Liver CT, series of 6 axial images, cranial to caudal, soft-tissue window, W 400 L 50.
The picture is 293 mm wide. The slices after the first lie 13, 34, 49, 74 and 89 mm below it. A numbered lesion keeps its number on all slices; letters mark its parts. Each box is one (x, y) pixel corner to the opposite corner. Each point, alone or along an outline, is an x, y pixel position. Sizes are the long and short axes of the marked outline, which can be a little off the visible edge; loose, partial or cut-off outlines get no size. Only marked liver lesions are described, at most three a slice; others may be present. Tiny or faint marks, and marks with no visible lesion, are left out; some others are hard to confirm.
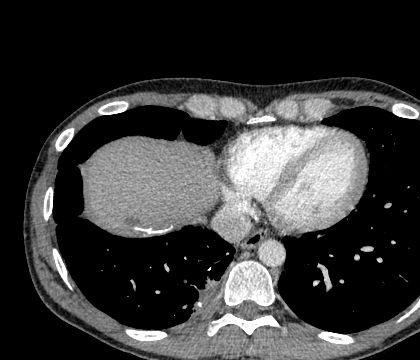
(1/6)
(1) A hypoattenuating focal lesion is seen in the right lobe, toward the back; it measures about 8 by 6 mm on this slice. It is too small to characterize. It lies within (126, 218) to (137, 226).
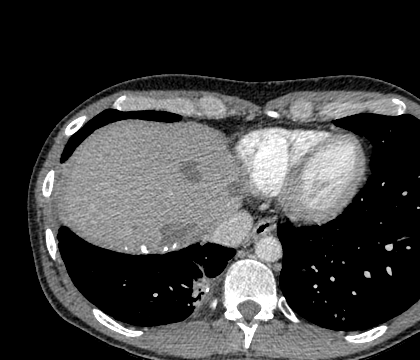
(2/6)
Three focal liver lesions are marked on this slice. (2) 23 by 17 mm oval hypoattenuating lesion in the right hepatic lobe, toward the back, within (160, 223) to (190, 246). (3) 18 by 13 mm hypoattenuating focal lesion in the liver, within (179, 162) to (201, 182). (4) Rounded hypoattenuating lesion, 11 by 10 mm, in the liver, within (228, 181) to (242, 195). Lesion 2 is hypoattenuating to the liver parenchyma by about 40 HU (40 versus 80 HU).
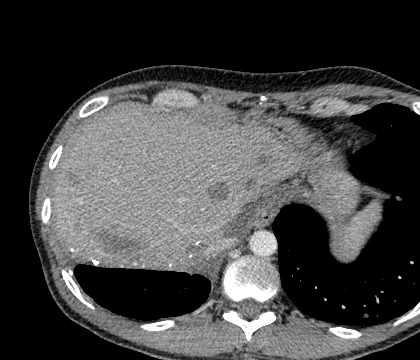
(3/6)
Five marked liver lesions are seen on this slice. (5) Oval hypoattenuating lesion, 32 by 19 mm, in the right hepatic lobe, posteriorly, within (98, 231) to (140, 262). (6) 16 by 13 mm hypoattenuating focal lesion in the liver, within (205, 182) to (228, 200). (7) 7 mm hypoattenuating focal lesion in the liver, within (246, 179) to (255, 187). Lesion 7 is too small to characterize. Lesion 5 measures about 45 HU against about 85 HU in the liver around it.
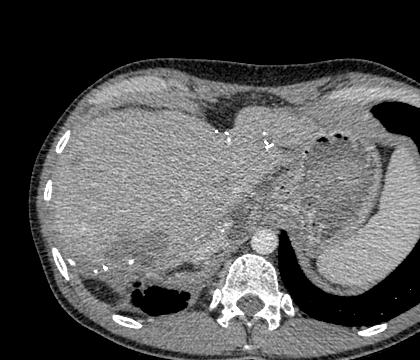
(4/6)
This slice shows at least two marked liver lesions. (5) Hypoattenuating mass, 47 by 25 mm, in the right liver lobe, toward the back, within (105, 231) to (168, 268). (8) Hypoattenuating focal lesion, in the right hepatic lobe, at (75, 161). This slice passes near its upper end. Lesion 5 is hypoattenuating to the liver parenchyma by about 40 HU (45 versus 85 HU).
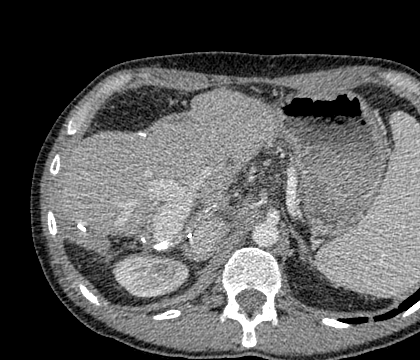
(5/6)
(9) Hypoattenuating focal lesion in the liver. Location on the image: (230, 161).
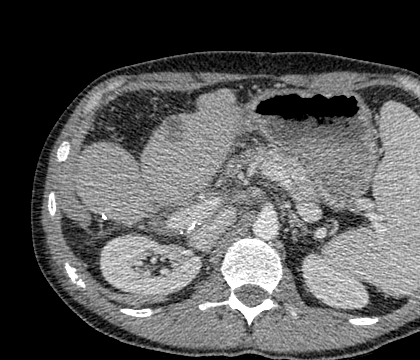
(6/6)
(10) This slice shows a hypoattenuating focal lesion in the liver, subcapsular, about 17 by 15 mm. Its attenuation is about 40 HU; the adjacent liver is about 90 HU. Position: (164, 118) to (183, 141).
IMPRESSION: More than 15 liver lesions are marked in the scan in both lobes. The largest spans 50 mm transverse, 38 mm anteroposterior and 48 mm craniocaudal, volume about 22 mL.